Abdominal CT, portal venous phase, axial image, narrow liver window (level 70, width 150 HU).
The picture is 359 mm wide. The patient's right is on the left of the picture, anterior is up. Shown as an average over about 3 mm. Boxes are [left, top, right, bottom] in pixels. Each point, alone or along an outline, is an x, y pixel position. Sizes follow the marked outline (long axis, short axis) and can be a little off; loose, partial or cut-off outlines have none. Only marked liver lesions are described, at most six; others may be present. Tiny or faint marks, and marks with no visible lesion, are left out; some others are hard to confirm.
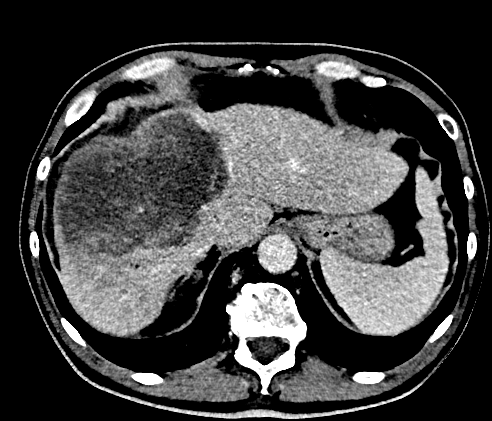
Description: There is a poorly enhancing, hypoattenuating lesion mainly in the right lobe, measuring about 137 x 94 mm. Its attenuation is about 35 HU; the adjacent liver is about 85 HU. Position: [56, 113, 227, 255].
IMPRESSION: Poorly enhancing, hypoattenuating lesion, 13.7 cm, mainly in the right lobe.